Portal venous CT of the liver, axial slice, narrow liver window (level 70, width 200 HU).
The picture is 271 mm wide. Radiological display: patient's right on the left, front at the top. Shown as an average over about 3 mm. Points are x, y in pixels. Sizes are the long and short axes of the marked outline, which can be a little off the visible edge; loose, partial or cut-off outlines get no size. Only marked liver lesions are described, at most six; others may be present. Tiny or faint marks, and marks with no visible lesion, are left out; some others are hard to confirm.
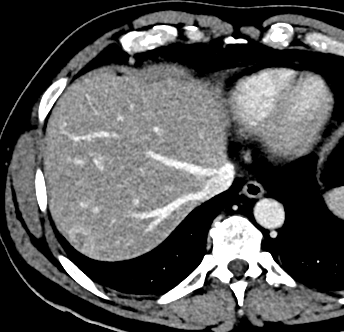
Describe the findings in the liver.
This slice shows a hypoattenuating lesion in the right liver lobe, toward the back.
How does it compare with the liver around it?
Its attenuation is about 75 HU; the adjacent liver is about 95 HU.
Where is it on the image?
It lies at (80, 241).